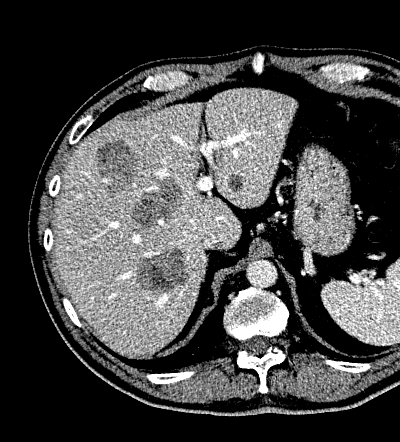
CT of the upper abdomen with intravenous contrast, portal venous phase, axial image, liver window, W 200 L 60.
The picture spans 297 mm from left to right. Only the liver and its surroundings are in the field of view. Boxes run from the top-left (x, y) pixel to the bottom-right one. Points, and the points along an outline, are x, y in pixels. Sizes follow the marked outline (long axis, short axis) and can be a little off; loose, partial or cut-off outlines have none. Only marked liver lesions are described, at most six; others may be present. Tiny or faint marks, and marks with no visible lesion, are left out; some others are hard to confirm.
Four marked liver lesions are seen on this slice. (1) Oval hypoattenuating, poorly enhancing lesion, 40 by 30 mm, in the right lobe, outline 174,248 179,249 183,254 185,269 187,273 185,282 167,291 152,291 144,288 137,278 138,268 142,260 159,255. (2) Poorly enhancing, hypoattenuating lesion, 40 by 32 mm, in the right liver lobe, outline 112,141 122,141 128,146 134,154 137,163 136,176 132,183 122,190 114,193 108,191 106,187 106,182 99,172 96,160 96,152 98,148 105,143. (3) Poorly enhancing, hypoattenuating mass, 43 by 25 mm, mainly in the right lobe, outline 165,178 174,181 179,186 181,190 180,205 171,213 168,218 159,220 151,226 143,227 132,218 131,214 133,205 139,195 143,192 156,190 158,188 159,182. (4) Round hypoattenuating focal lesion, 12 by 11 mm, in the left lobe, outline 233,175 239,176 242,180 242,187 238,190 232,189 229,185 230,178. Lesion 1's attenuation is about 45 HU; the adjacent liver is about 90 HU.